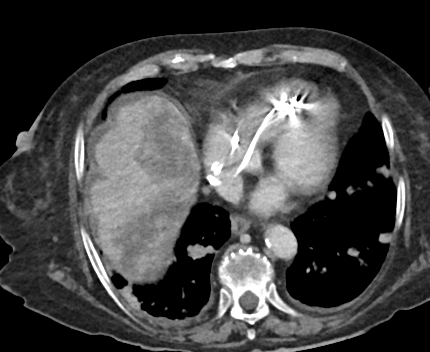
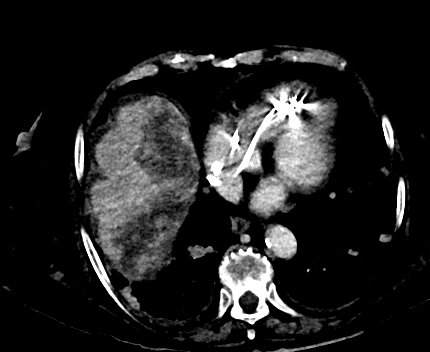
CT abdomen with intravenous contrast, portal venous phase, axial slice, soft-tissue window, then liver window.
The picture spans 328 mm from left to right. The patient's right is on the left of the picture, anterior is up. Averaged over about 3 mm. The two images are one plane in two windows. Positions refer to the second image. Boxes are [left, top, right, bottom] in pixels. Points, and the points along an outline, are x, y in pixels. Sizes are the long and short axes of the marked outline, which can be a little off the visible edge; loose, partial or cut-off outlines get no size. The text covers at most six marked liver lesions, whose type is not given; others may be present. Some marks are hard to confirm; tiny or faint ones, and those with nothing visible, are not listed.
- Findings: Large hypoattenuating mass lesion mostly in the right hepatic lobe, subcapsular. This slice passes near its upper end.
- Appearance: It measures about 55 HU against about 105 HU in the liver around it. It is partially enhancing, ranging from about 30 to 90 HU. Its outline is notched, as when neighboring lesions touch.
- Position: It lies at (164, 153).
- Impression: Large hypoattenuating mass lesion mostly in the right hepatic lobe.